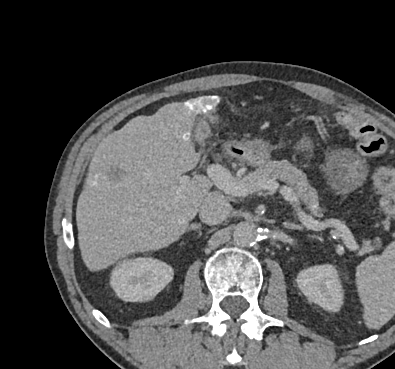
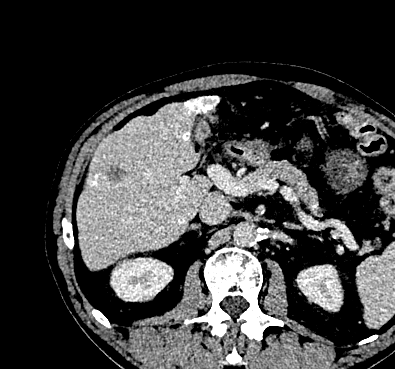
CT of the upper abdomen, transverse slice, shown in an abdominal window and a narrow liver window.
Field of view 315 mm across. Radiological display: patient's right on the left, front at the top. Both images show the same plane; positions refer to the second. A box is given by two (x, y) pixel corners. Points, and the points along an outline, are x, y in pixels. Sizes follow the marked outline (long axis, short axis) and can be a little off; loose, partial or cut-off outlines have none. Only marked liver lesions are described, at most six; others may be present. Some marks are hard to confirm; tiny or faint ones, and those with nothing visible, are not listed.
Description: This slice shows two marked liver lesions. (1) 26 x 13 mm hyperattenuating focal lesion in the left hepatic lobe, outline (203, 95) (212, 95) (217, 98) (216, 104) (211, 109) (202, 110) (200, 108) (186, 107) (186, 103) (188, 101). (2) Hypoattenuating lesion, 17 x 14 mm, in the right liver lobe, outline (109, 166) (118, 166) (124, 170) (125, 175) (122, 180) (113, 182) (107, 178) (105, 171). Lesion 1 measures about 130 HU against about 70 HU in the liver around it.
Conclusion: Two liver lesions in both lobes, the largest 2.6 cm on this slice.